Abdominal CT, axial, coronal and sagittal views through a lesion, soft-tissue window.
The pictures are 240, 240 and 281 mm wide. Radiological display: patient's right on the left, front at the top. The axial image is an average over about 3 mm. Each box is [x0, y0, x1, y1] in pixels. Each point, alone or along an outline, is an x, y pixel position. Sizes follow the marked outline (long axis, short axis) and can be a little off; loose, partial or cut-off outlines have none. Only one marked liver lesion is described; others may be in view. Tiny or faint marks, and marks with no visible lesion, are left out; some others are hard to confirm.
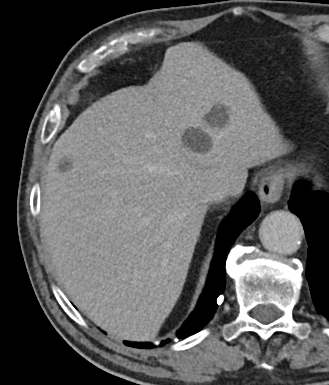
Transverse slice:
Hypoattenuating lesion in the right liver lobe, about 1.2 x 1.0 cm. It measures about 20 HU against about 80 HU in the liver around it. Its bounding box is [57, 157, 72, 171].
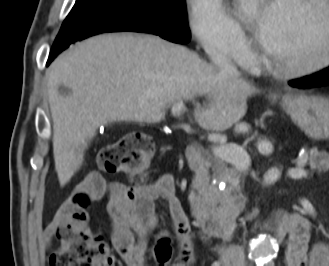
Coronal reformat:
1.2 x 0.9 cm. Position: [57, 84, 72, 96].
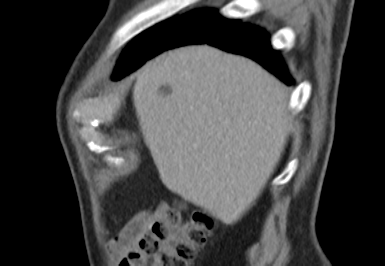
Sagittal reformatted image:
1.1 x 1.0 cm. Location on the image: [158, 84, 172, 96].
Conclusion: The lesion is 1.2 x 1.2 x 1.0 cm in extent (transverse x anteroposterior x craniocaudal), about 0.65 mL.